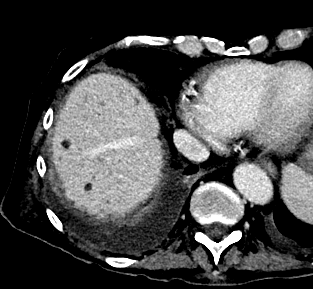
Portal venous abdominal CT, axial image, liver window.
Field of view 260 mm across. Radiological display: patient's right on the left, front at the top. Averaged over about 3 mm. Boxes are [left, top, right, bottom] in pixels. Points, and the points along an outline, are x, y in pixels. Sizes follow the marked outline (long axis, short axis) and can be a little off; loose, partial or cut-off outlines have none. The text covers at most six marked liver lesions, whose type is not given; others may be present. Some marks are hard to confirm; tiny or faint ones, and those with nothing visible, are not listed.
Description: At least two marked liver lesions are seen on this slice. (1) 8 mm hypoattenuating lesion in the right hepatic lobe, within [61, 140, 70, 148]. (2) Hypoattenuating focal lesion, 7 mm, in the right liver lobe, within [85, 183, 91, 190]. At this size, both are too small to characterize.
Conclusion: Multiple liver lesions in the right lobe, up to 8 mm here.